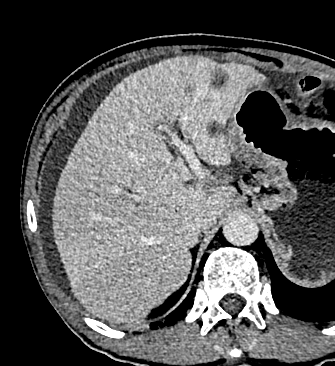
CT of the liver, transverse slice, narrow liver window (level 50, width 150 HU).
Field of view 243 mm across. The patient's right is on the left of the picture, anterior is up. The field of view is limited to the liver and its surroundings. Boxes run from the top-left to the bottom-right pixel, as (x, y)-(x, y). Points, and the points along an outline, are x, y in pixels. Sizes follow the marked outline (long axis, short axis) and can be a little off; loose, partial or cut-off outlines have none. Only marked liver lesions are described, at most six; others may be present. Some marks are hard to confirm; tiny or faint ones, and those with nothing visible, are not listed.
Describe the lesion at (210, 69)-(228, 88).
Round hypoattenuating lesion in the left liver lobe, about 15 x 14 mm. Its attenuation is about 35 HU; the adjacent liver is about 80 HU.
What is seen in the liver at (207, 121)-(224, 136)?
Rounded hypoattenuating focal lesion in the left lobe, about 13 x 12 mm. Its attenuation is about 35 HU; the adjacent liver is about 75 HU.